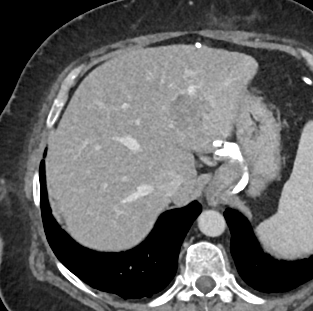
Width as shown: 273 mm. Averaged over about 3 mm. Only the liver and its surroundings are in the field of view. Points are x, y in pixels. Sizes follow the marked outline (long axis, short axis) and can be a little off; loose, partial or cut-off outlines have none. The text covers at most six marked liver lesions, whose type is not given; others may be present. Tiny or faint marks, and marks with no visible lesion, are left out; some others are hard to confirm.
Portal venous CT of the liver, axial image, soft-tissue window.
- Findings: This slice shows a hypoattenuating mass lesion in the left hepatic lobe, about 38 x 30 mm.
- Appearance: It is hypoattenuating to the liver parenchyma by about 25 HU (70 versus 95 HU).
- Impression: Hypoattenuating mass lesion, 3.8 cm, in the left hepatic lobe.